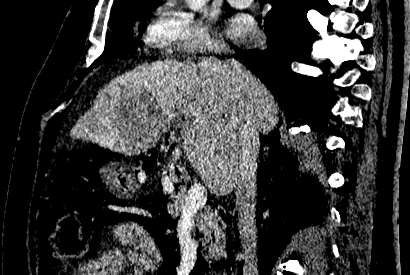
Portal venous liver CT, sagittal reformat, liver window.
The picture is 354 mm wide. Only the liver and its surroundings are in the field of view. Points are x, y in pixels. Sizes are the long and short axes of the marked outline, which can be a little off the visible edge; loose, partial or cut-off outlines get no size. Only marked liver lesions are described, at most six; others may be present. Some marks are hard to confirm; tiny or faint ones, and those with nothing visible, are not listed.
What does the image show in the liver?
This plane shows a rounded hypoattenuating mass in the left liver lobe, about 52 x 44 mm.
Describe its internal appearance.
It is hypoattenuating to the liver parenchyma by about 20 HU (70 versus 90 HU).